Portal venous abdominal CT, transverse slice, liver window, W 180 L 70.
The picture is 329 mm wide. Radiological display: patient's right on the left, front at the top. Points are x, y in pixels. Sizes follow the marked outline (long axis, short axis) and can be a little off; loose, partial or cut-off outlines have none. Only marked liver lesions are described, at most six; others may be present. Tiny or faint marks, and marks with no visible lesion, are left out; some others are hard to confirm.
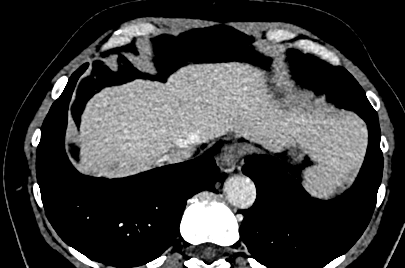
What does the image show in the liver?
An oval hypoattenuating focal lesion is seen in the right hepatic lobe; it measures about 10 by 7 mm on this slice.
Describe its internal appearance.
It is hypoattenuating to the liver parenchyma by about 25 HU (70 versus 95 HU).
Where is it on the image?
It lies at (113, 167).